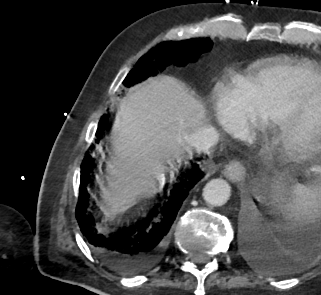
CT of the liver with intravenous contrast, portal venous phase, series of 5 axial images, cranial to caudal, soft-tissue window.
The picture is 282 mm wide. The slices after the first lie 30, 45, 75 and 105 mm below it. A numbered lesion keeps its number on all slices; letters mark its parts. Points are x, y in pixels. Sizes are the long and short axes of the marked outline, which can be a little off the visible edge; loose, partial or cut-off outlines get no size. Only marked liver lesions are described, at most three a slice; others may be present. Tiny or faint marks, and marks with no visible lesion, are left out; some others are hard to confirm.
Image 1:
No liver lesion is outlined on this slice.
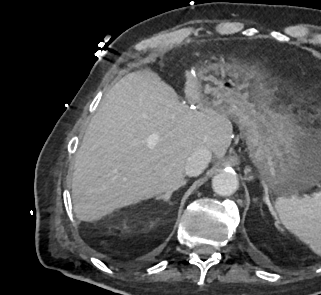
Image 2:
No liver lesion is outlined on this slice.
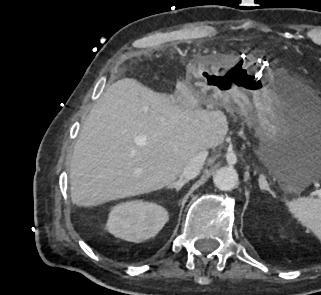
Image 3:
No liver lesion is outlined on this slice.
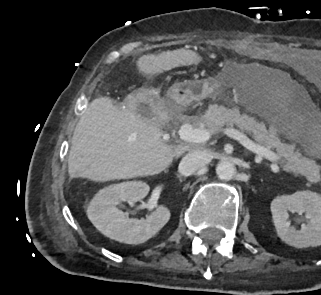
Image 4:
No focal liver lesion is marked on this slice.
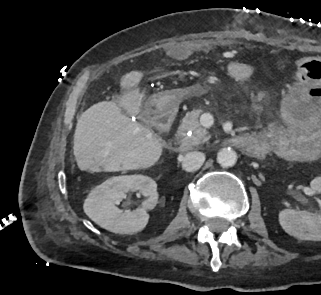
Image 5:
No focal liver lesion is marked on this slice.
IMPRESSION: No liver lesion was marked on any slice.